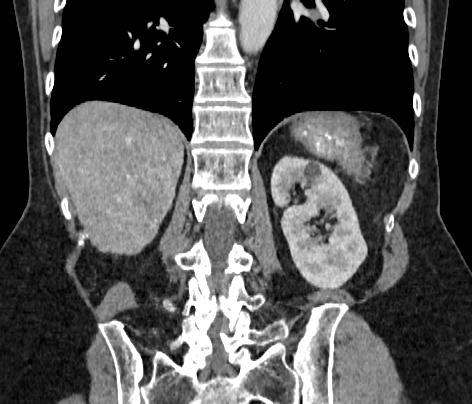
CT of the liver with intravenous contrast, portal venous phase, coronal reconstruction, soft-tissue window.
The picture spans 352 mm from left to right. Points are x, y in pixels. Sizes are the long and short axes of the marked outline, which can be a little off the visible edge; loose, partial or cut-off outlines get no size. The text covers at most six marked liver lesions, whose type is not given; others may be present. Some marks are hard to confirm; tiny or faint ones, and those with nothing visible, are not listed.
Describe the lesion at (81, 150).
Hypoattenuating lesion in the right hepatic lobe.
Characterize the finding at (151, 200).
Hypoattenuating lesion mainly in the right lobe. Its attenuation is about 80 HU; the adjacent liver is about 100 HU.